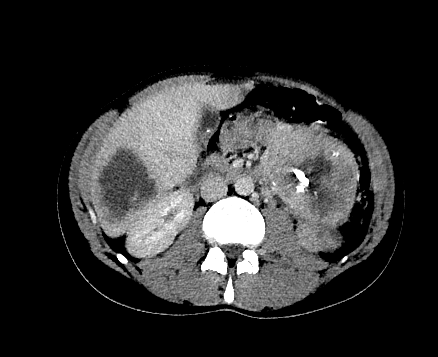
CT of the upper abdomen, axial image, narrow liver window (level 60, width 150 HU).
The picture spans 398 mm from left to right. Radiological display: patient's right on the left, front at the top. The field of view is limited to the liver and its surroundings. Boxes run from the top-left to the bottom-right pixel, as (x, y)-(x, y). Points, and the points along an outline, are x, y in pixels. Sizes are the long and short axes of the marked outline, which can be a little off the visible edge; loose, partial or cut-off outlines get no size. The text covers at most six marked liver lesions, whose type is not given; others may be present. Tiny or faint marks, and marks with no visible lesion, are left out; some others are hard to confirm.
There is a hypoattenuating lesion in the right lobe, measuring about 6.8 x 5.5 cm. Its attenuation is about 30 HU; the adjacent liver is about 80 HU. Its bounding box is (98, 148)-(156, 222).